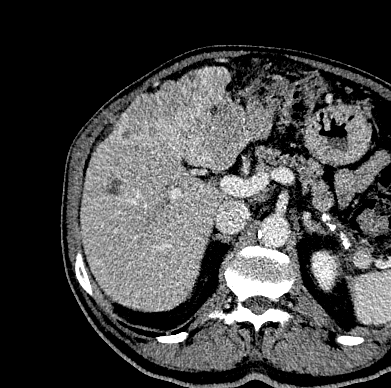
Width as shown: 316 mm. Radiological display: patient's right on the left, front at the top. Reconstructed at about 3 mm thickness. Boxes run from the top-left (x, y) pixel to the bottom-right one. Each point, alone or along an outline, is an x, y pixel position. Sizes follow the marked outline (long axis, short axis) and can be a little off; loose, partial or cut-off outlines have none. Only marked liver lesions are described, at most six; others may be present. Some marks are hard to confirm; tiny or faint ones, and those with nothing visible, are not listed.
CT of the liver with intravenous contrast, portal venous phase, transverse slice, liver window, W 180 L 60.
- Findings: This slice shows at least two marked liver lesions. (1) Large almost isoattenuating lesion mainly in the left lobe, abutting the liver capsule, at (212, 130). (2) Hypoattenuating focal lesion, 1.4 x 1.1 cm, in the right liver lobe, within (106, 180) to (120, 194).
- Impression: Multiple liver lesions in both lobes.